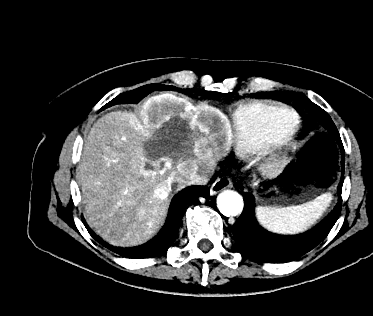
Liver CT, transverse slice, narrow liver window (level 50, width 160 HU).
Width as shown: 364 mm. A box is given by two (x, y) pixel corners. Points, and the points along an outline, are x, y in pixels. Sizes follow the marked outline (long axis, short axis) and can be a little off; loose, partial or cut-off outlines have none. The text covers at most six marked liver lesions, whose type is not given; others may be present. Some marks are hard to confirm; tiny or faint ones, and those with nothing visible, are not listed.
- Findings: This slice shows four marked areas, which belong to two liver lesions. (1a) Large lobulated hypoattenuating part, mainly in the left lobe, at (176, 137). (1b) Hyperattenuating part, in the right hepatic lobe, at (159, 193). (2) 0.7 cm hypoattenuating lesion in the liver, outline (173, 182) (176, 182) (178, 185) (176, 187) (173, 187) (172, 186). (1c) Hypoattenuating part, in the liver, at (148, 164). At this size, lesion 2 is too small to characterize.
- Appearance: Part 1a measures about 55 HU against about 75 HU in the liver around it. It is heterogeneous, ranging from about 20 to 95 HU. It may consist of adjoining lesions.
- Impression: Multiple liver lesions in both lobes.